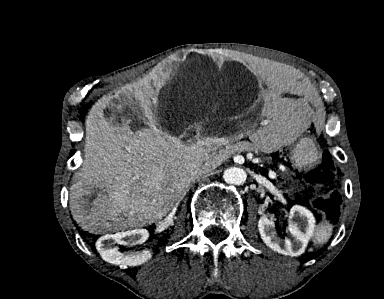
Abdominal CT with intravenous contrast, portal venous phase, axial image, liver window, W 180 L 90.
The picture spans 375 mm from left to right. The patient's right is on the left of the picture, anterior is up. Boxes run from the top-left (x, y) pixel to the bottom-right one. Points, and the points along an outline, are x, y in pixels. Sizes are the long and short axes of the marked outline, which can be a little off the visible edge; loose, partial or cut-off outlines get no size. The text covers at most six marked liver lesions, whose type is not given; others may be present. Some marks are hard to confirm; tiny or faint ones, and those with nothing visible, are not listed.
Three focal liver lesions are marked on this slice. (1) 112 x 96 mm hypoattenuating, poorly enhancing lesion mainly in the left lobe, outline 190,51 221,53 241,67 243,65 254,76 258,83 261,102 260,117 254,129 232,136 206,136 198,138 194,143 184,144 178,137 158,126 152,110 157,99 152,86 153,77 164,63. (2) Hypoattenuating lesion, 47 x 38 mm, mostly in the right hepatic lobe, outline 123,91 130,91 139,100 144,110 145,116 147,118 147,127 137,131 132,131 129,129 124,128 119,128 112,125 104,117 103,109 112,98 117,96 119,93. (3) Ovoid mildly hypoattenuating lesion, 34 x 26 mm, in the right hepatic lobe, outline 89,186 99,186 103,188 106,192 106,199 104,201 104,204 102,208 99,210 94,211 88,215 84,215 78,211 75,199 80,193. Lesion 1 measures about 35 HU against about 95 HU in the liver around it.